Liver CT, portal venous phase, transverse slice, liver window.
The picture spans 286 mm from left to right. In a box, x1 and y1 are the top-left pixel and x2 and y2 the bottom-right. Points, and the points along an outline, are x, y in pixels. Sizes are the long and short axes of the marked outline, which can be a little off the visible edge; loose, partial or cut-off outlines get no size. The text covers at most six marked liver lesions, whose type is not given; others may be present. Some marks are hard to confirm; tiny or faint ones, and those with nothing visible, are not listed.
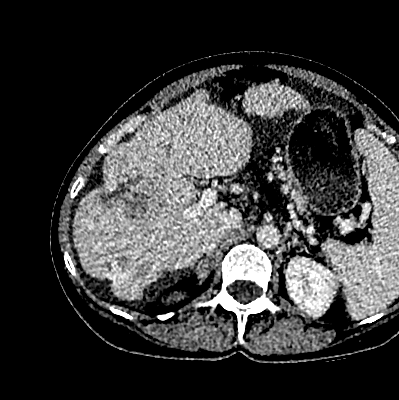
Findings: This slice shows a hypoattenuating mass in the right liver lobe. Its attenuation is about 70 HU; the adjacent liver is about 90 HU. Location on the image: (138, 202).
Conclusion: Hypoattenuating mass in the right liver lobe.